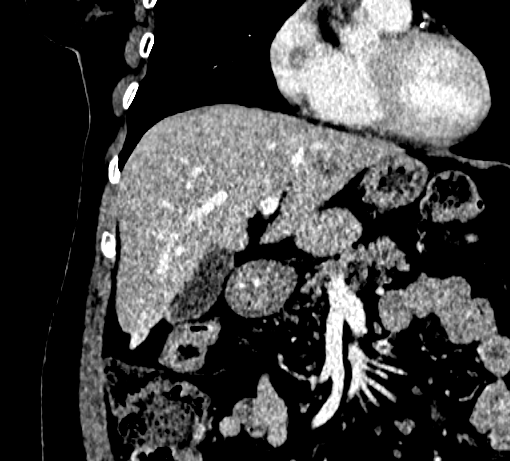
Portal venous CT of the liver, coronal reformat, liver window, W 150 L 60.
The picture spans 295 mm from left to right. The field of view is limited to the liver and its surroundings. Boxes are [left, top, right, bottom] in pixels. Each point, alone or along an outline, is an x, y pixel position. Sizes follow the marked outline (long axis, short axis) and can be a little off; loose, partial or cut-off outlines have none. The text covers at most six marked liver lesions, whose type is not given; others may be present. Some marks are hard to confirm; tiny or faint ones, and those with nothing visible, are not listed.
FINDINGS: There is an ovoid hypoattenuating lesion in the left liver lobe, measuring about 15 x 11 mm. Its attenuation is about 50 HU; the adjacent liver is about 75 HU. Position: [315, 157, 338, 177].
Impression: Ovoid hypoattenuating lesion in the left liver lobe, 1.5 cm on this plane.